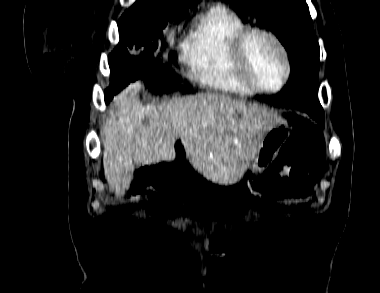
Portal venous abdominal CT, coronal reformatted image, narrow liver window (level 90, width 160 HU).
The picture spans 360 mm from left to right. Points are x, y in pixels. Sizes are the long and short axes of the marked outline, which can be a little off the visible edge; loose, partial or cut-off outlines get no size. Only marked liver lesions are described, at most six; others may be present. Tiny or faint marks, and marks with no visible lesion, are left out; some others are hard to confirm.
There is an ovoid hypoattenuating focal lesion in the left liver lobe, measuring about 10 by 6 mm. It lies at (236, 114).